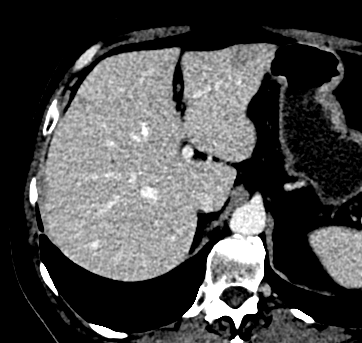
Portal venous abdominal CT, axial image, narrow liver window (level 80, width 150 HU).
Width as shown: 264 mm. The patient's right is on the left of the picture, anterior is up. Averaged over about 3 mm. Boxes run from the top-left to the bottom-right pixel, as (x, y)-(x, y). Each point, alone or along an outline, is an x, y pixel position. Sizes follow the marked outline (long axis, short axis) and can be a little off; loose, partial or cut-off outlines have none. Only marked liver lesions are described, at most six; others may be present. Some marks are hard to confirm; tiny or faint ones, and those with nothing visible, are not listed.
Round slightly hypoattenuating lesion in the left lobe. It is larger on the slices above. Its attenuation is about 85 HU; the adjacent liver is about 100 HU. Location on the image: (241, 56).